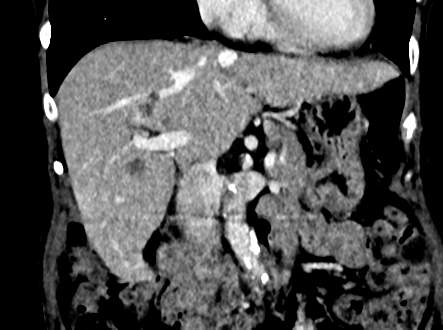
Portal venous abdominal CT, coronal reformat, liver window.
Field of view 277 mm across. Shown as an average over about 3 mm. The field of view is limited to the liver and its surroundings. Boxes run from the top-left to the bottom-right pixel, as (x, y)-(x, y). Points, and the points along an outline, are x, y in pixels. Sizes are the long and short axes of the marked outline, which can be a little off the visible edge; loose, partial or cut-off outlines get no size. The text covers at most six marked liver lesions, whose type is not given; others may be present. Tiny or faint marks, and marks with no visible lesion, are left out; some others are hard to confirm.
At least two marked liver lesions are seen on this plane. (1) 12 x 10 mm hypoattenuating lesion in the right liver lobe, outline (134, 158) (140, 158) (145, 165) (145, 169) (140, 173) (130, 173) (127, 170) (127, 163). (2) Hypoattenuating lesion in the liver, at (147, 108). Only its margin lies in this plane. Lesion 1 is hypoattenuating to the liver parenchyma by about 40 HU (65 versus 105 HU).